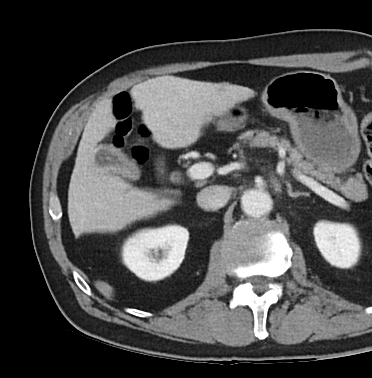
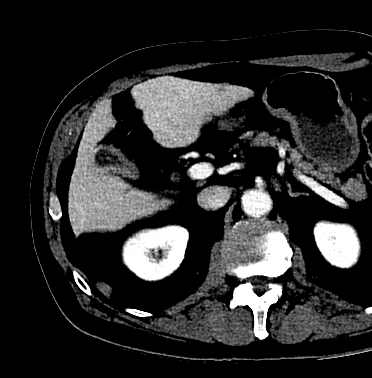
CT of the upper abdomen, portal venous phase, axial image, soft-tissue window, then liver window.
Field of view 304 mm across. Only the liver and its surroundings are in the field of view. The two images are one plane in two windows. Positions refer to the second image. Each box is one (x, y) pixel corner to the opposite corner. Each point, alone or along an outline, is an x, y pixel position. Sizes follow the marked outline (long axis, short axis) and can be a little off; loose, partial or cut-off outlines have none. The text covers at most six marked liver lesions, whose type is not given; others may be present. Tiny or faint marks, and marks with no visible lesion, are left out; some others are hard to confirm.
{"findings": "A hypoattenuating focal lesion is seen in the left liver lobe, subcapsular.", "position": "(221, 87).", "impression": "Hypoattenuating focal lesion in the left liver lobe on this slice."}